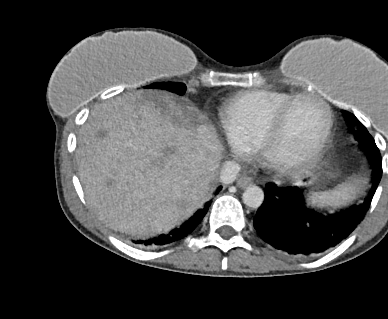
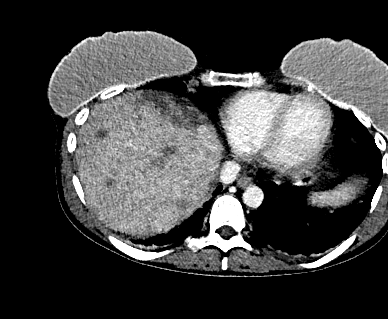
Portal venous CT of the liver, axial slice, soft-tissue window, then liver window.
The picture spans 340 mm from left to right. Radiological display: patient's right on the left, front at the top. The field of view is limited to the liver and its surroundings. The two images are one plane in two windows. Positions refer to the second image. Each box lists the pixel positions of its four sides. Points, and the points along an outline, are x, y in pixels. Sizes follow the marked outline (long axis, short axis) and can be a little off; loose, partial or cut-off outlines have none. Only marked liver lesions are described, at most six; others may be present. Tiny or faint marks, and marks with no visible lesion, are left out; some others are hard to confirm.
On this image: Five marked liver lesions are seen on this slice. (1) Poorly enhancing, hypoattenuating mass lesion, in the liver, subcapsular, at (171, 107). It is larger on the slices below. (2) Hypoattenuating lesion, mostly in the right hepatic lobe, at (164, 155). (3) 9 mm hypoattenuating focal lesion in the liver, outline (181, 200) (184, 200) (187, 203) (187, 207) (185, 209) (181, 209) (178, 206) (178, 203). (4) Hypoattenuating focal lesion, 10 x 8 mm, in the right lobe, outline (99, 130) (104, 130) (106, 132) (106, 135) (102, 138) (96, 136) (96, 133). (5) 7 x 5 mm hypoattenuating focal lesion in the right liver lobe, outline (109, 180) (112, 180) (112, 184) (110, 186) (107, 185) (107, 182). At this size, lesion 5 is too small to characterize. Lesion 1 is hypoattenuating to the liver parenchyma by about 35 HU (45 versus 80 HU).
Summary: Five liver lesions on this slice. All are hypoattenuating to the liver.